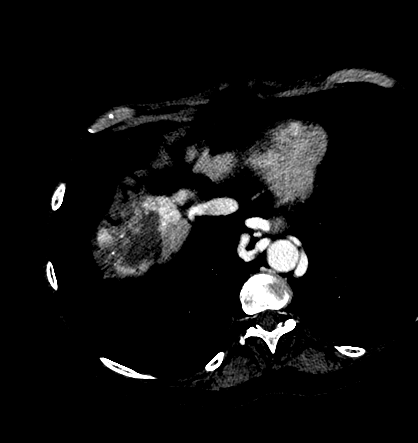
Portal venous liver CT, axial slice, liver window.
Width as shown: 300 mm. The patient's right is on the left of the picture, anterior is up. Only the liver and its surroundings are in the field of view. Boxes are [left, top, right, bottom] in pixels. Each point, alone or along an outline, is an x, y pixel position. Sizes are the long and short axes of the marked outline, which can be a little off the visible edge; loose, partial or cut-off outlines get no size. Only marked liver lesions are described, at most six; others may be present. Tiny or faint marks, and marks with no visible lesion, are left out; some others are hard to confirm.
- Findings: A mass lesion is seen in the right hepatic lobe.
- Appearance: It enhances only in part, measuring from about 30 to 95 HU.
- Position: It lies at (140, 243).
- Impression: Mass lesion in the right hepatic lobe.